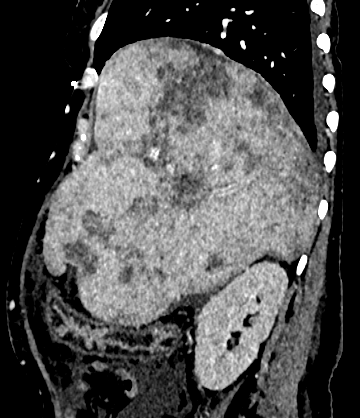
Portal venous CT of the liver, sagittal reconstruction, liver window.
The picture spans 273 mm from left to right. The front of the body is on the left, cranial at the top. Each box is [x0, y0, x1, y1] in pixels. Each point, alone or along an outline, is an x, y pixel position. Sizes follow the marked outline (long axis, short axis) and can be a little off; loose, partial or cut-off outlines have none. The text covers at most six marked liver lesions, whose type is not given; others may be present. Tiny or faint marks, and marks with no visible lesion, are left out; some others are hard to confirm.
FINDINGS: This plane shows at least nine marked areas, which belong to at least five liver lesions. (1a) Large hypoattenuating part, in the right lobe, at (193, 85). (1b) Large part with heterogeneous enhancement in the right liver lobe, at (263, 143). (1c) Lobulated hypoattenuating part in the liver, 56 by 32 mm overall, within [61, 210, 117, 280]. (1d) Lobulated hypoattenuating part, 63 by 32 mm overall, mainly in the right lobe, outline 191,168 201,169 207,179 207,196 198,207 176,205 163,196 158,203 157,209 153,213 134,213 130,210 135,199 147,193 155,194 160,187 165,184 165,179 173,179 179,170. (2) Hypoattenuating mass lesion, in the liver, at (133, 260). (3) Round hypoattenuating, poorly enhancing lesion, 18 by 16 mm, in the right hepatic lobe, within [205, 252, 225, 273]. Part 1a's attenuation is about 55 HU; the adjacent liver is about 95 HU. It is partially enhancing, ranging from about 30 to 90 HU. It may consist of adjoining lesions.
IMPRESSION: Multiple liver lesions.